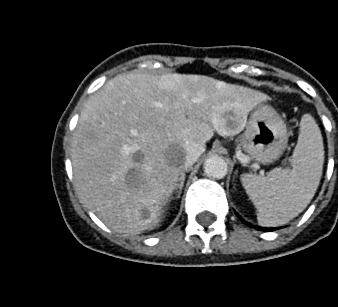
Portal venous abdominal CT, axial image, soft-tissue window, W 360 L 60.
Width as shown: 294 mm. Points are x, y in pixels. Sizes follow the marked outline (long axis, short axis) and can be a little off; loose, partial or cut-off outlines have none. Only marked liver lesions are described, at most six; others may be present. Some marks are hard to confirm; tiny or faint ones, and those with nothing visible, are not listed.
Findings: There are at least five marked areas on this slice; they are parts of at least three liver lesions. (1a) Hypoattenuating part mainly in the right lobe, at (137, 181). (2) 26 by 25 mm focal lesion with heterogeneous enhancement mainly in the left lobe, at (230, 120). (1b) Round poorly enhancing, hypoattenuating part, 23 by 20 mm, in the liver, at (174, 155). (1c) 13 by 11 mm round hypoattenuating part in the right hepatic lobe, at (138, 157). (3) 11 by 10 mm round hypoattenuating lesion in the right lobe, posteriorly, at (145, 213).
IMPRESSION: Multiple liver lesions in both lobes.